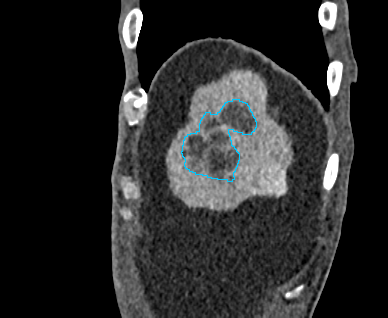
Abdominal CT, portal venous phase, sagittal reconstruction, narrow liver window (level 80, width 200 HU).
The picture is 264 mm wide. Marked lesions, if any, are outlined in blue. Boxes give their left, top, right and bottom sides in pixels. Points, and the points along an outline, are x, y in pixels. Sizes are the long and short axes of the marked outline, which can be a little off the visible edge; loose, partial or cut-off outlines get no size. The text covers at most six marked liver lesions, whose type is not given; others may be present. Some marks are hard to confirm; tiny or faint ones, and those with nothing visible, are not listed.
This plane shows a hypoattenuating lesion in the right lobe, about 59 by 43 mm overall. It measures about 50 HU against about 95 HU in the liver around it. It enhances only in part, measuring from about 30 to 85 HU. It could be a cluster of lesions or two adjacent lesions that have merged.